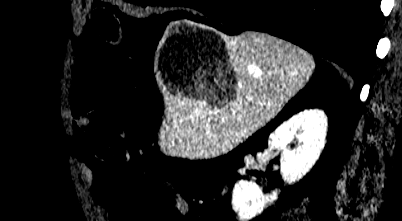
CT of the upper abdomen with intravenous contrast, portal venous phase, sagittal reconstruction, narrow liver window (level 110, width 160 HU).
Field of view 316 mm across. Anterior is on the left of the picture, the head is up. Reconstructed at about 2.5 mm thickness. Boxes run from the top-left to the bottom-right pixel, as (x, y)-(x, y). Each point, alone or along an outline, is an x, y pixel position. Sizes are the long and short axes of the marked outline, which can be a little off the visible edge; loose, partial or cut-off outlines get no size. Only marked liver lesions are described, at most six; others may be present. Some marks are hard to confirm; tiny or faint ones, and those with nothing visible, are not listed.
Description: Oval hypoattenuating mass lesion in the liver, about 76 x 57 mm. Its attenuation is about 45 HU; the adjacent liver is about 135 HU. It is partially enhancing. It lies within (158, 22)-(236, 107).
Impression: Oval hypoattenuating mass lesion in the liver, 7.6 cm on this plane.